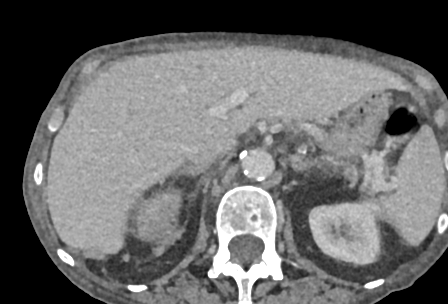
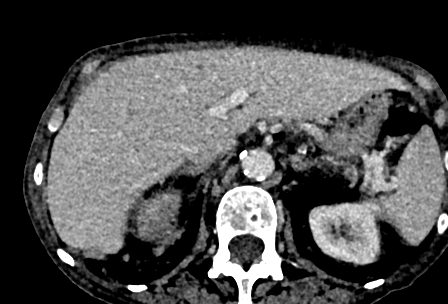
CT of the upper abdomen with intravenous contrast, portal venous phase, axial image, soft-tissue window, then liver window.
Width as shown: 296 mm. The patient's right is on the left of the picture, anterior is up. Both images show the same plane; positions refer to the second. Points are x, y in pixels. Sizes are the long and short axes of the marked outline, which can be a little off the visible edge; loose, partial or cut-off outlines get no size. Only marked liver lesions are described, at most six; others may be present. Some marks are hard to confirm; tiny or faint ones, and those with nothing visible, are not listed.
- Findings: This slice shows a hypoattenuating lesion in the liver, about 0.5 cm. It is too small to characterize.
- Position: (200, 67).
- Impression: Hypoattenuating lesion, 5 mm, in the liver.